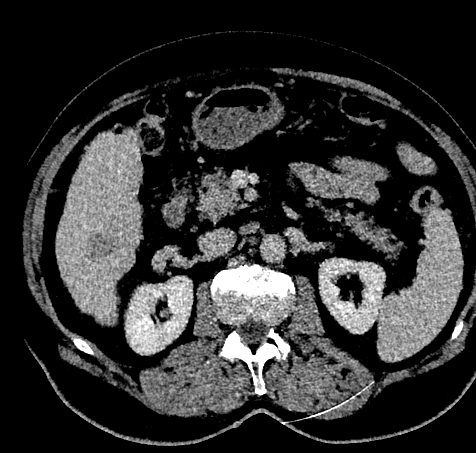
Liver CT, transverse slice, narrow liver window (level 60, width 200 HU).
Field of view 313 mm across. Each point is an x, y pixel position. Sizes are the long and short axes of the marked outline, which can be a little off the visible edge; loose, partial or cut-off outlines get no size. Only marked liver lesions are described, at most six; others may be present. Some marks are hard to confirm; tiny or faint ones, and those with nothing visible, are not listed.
On this image: There is a hypoattenuating focal lesion in the right liver lobe, measuring about 22 x 18 mm. Its attenuation is about 60 HU; the adjacent liver is about 80 HU.
IMPRESSION: Hypoattenuating focal lesion in the right liver lobe, up to 2.2 cm here.